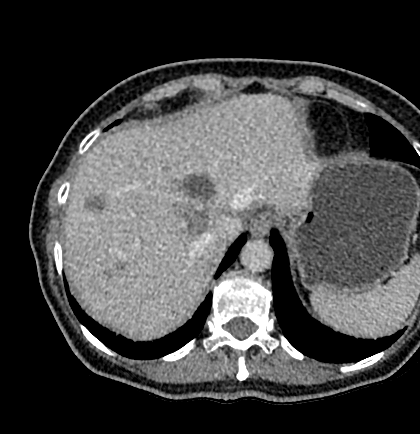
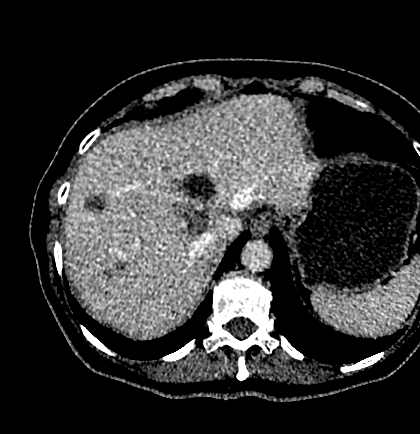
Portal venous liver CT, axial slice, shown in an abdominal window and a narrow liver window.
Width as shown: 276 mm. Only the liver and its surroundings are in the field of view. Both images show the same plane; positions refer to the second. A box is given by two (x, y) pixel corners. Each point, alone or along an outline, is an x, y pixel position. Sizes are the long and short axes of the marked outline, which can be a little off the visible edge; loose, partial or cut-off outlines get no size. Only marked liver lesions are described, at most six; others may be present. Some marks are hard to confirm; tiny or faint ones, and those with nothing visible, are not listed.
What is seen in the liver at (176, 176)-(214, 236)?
Hypoattenuating mass lesion in the liver, about 40 by 23 mm. Its attenuation is about 50 HU; the adjacent liver is about 110 HU. It enhances only in part, measuring from about 0 to 100 HU. It is well defined.
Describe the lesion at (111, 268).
Hypoattenuating focal lesion in the right hepatic lobe. This slice passes near its upper end. It measures about 85 HU against about 105 HU in the liver around it.
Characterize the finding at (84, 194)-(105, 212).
Round poorly enhancing, hypoattenuating focal lesion in the right liver lobe, about 15 by 13 mm. It is hypoattenuating to the liver parenchyma by about 65 HU (45 versus 110 HU).